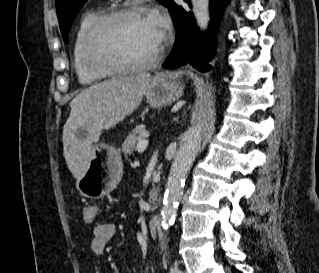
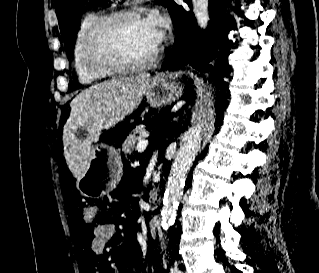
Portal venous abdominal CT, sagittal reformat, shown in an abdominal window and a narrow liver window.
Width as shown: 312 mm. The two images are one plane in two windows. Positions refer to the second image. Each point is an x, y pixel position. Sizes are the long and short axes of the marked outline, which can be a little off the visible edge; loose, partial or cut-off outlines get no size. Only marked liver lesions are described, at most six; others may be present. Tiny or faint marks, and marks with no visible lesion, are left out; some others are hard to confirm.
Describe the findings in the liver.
A round hypoattenuating lesion is seen in the left liver lobe; it measures about 1.4 x 1.2 cm on this plane.
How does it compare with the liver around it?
It measures about 20 HU against about 80 HU in the liver around it. It is well defined.
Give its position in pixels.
Location on the image: (81, 133).